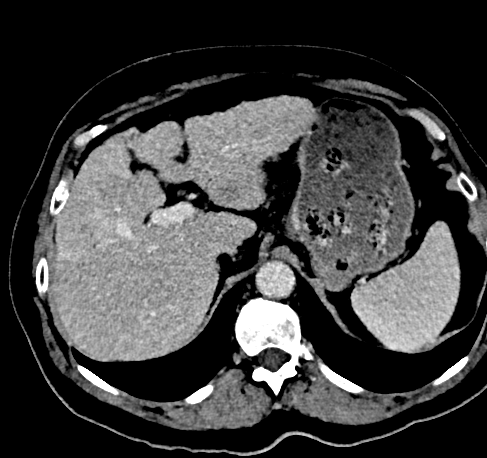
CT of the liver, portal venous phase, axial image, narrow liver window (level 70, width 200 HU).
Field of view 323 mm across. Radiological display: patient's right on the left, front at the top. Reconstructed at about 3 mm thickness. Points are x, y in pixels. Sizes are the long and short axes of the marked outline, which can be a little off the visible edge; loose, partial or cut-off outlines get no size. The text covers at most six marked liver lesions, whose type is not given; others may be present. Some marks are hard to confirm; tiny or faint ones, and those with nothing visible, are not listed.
Findings: There is a round faintly hypoattenuating lesion in the liver, measuring about 1.3 x 1.1 cm. It measures about 70 HU against about 85 HU in the liver around it. It lies at (227, 195).
IMPRESSION: Round faintly hypoattenuating lesion in the liver, up to 1.3 cm here.